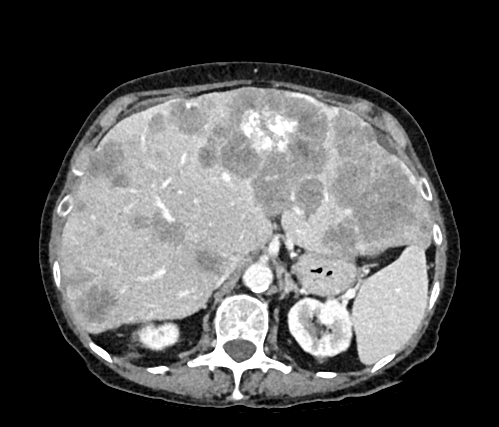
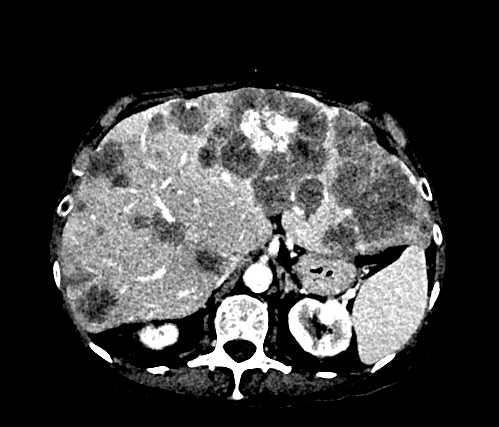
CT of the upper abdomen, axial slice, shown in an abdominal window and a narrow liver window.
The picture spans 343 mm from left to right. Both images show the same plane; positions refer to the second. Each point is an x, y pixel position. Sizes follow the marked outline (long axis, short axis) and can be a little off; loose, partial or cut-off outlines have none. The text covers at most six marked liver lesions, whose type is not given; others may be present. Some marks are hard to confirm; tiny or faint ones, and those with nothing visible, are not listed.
- Findings: This slice shows nine marked areas, which belong to four liver lesions. (1a) Lobulated heterogeneous part, 154 x 88 mm overall, mainly in the left lobe, at (279, 141). (1b) Hypoattenuating part mostly in the left hepatic lobe, 46 x 27 mm overall, at (190, 117). (1c) Hypoattenuating part, 34 x 29 mm, mostly in the right hepatic lobe, at (108, 162). (2a) Round hypoattenuating part, 28 x 27 mm, in the right lobe, posteriorly, at (96, 302). (1d) Lobulated hypoattenuating part, 39 x 17 mm overall, in the liver, at (163, 230). (1e) Hypoattenuating part, 23 x 15 mm, in the liver, at (210, 263).
- Appearance: Part 1a's attenuation is heterogeneous, from about 70 to 180 HU. It could be a cluster of lesions or two adjacent lesions that have merged.
- Impression: Multiple liver lesions in both lobes, up to 15.4 cm here.